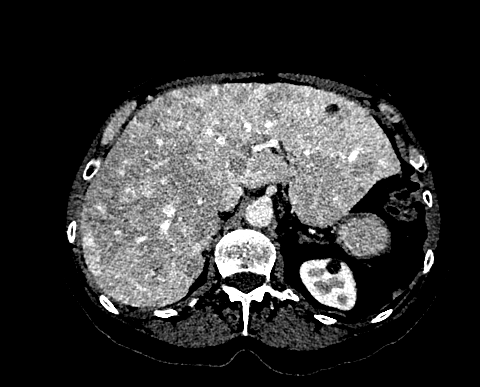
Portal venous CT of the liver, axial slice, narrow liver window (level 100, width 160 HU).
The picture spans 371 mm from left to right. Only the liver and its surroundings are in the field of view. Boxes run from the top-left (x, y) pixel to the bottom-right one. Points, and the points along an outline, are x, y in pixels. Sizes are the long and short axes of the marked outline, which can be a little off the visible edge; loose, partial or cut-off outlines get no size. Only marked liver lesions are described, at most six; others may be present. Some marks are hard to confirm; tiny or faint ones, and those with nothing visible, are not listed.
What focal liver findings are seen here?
At least five marked liver lesions are seen on this slice. (1) Faintly hypoattenuating lesion in the left liver lobe, at (280, 93). It is larger on the slices above. (2) Slightly hypoattenuating lesion, in the left hepatic lobe, at (361, 166). (3) Hypoattenuating lesion, 14 by 13 mm, in the liver, within (229, 157) to (246, 173). (4) Round hypoattenuating lesion in the liver, at (192, 267). This slice passes near its upper end. (5) Rounded hypoattenuating, poorly enhancing lesion, 11 by 9 mm, in the left hepatic lobe, within (325, 104) to (338, 115).
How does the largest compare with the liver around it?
Lesion 1's attenuation is about 115 HU; the adjacent liver is about 130 HU.